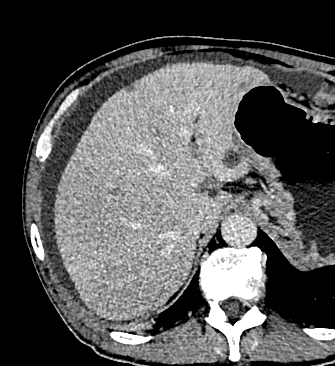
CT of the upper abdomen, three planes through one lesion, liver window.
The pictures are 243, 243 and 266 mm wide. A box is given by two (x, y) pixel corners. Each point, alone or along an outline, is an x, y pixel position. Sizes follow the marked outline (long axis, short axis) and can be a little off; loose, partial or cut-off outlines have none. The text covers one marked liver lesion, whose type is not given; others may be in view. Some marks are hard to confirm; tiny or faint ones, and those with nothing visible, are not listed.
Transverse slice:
A hypoattenuating focal lesion is seen in the liver; it measures about 1.7 x 1.4 cm on this slice. It measures about 40 HU against about 75 HU in the liver around it. Its outline runs through (205, 178) (213, 178) (217, 182) (219, 189) (218, 193) (215, 196) (209, 196) (196, 190) (198, 184).
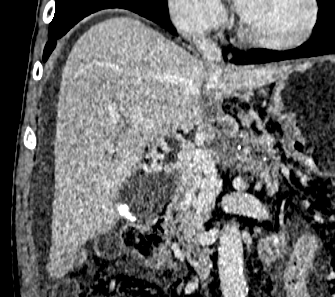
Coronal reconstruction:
It lies at (208, 102).
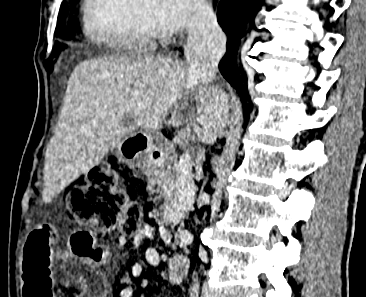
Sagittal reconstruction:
Position: (187, 102).
IMPRESSION: Hypoattenuating focal lesion in the liver.